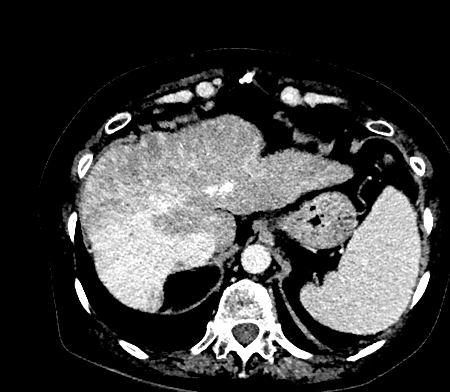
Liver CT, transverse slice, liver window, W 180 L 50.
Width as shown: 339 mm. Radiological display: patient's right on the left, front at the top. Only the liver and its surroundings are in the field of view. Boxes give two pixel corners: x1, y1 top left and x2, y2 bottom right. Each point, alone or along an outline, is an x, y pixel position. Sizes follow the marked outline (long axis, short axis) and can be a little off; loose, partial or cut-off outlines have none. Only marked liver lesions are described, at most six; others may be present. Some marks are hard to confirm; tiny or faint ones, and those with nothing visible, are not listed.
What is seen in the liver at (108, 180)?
Large lesion mainly in the right lobe.
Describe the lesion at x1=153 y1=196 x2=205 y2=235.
Lesion in the liver, about 44 x 24 mm.